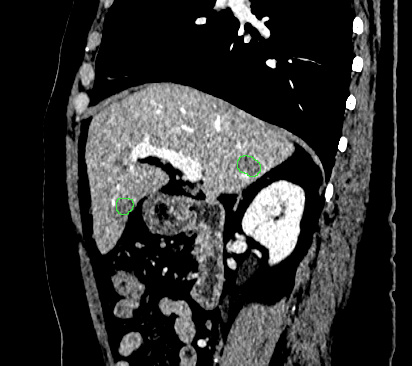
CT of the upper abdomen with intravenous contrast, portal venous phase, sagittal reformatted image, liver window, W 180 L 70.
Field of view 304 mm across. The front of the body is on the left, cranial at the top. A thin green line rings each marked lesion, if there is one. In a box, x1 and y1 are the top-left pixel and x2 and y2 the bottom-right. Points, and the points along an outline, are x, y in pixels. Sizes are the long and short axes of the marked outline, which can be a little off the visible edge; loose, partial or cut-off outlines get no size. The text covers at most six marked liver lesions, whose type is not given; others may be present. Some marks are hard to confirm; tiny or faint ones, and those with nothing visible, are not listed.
On this image: Two focal liver lesions are marked on this plane. (1) Oval hypoattenuating focal lesion, 17 by 12 mm, in the right lobe, at (246, 164). (2) 13 by 11 mm rounded hypoattenuating lesion in the liver, subcapsular, at (123, 205). Lesion 1 is hypoattenuating to the liver parenchyma by about 30 HU (65 versus 95 HU).
Conclusion: Multiple liver lesions, up to 1.7 cm here.